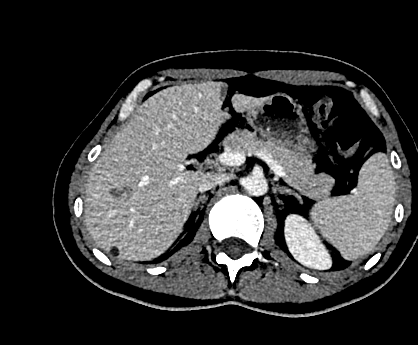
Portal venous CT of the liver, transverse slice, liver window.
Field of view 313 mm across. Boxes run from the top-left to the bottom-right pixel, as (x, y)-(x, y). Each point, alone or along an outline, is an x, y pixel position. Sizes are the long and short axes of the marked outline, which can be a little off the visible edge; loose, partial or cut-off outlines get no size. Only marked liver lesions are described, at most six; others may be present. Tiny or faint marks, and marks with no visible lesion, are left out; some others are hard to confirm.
Description: Two marked liver lesions are seen on this slice. (1) 17 by 10 mm oval hypoattenuating focal lesion in the right liver lobe, outline (125, 185) (130, 186) (132, 189) (131, 195) (129, 197) (118, 197) (111, 194) (112, 189) (119, 188). (2) Hypoattenuating lesion, 8 mm, in the right hepatic lobe, posteriorly, outline (112, 247) (115, 247) (118, 250) (116, 256) (112, 256) (109, 253). Lesion 1 measures about 70 HU against about 100 HU in the liver around it.
Conclusion: Two liver lesions in the right lobe, the largest 1.7 cm on this slice.